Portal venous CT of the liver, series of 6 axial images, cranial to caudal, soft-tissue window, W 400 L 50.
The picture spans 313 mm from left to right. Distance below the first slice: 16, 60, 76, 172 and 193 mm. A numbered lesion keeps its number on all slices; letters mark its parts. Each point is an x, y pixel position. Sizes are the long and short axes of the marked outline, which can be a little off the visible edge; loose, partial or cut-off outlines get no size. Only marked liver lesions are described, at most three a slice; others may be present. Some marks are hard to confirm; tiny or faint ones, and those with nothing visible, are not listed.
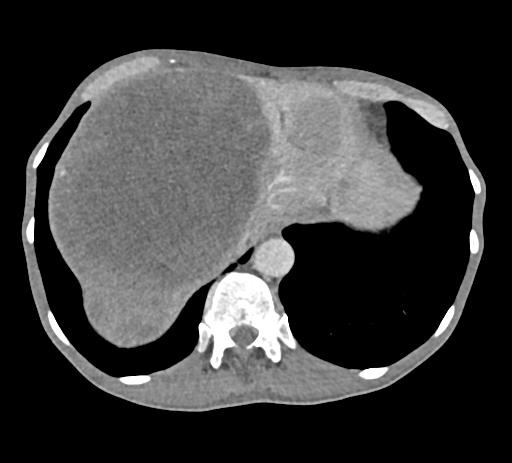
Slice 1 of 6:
There are three marked areas on this slice; they are parts of two liver lesions. (1) 177 x 120 mm ovoid hypoattenuating mass lesion in the liver, subcapsular, at (156, 187). (2a) Hypoattenuating part in the left lobe, at (316, 133). (2b) 11 x 8 mm oval hypoattenuating part in the left hepatic lobe, at (344, 185). Lesion 1 is hypoattenuating to the liver parenchyma by about 70 HU (40 versus 110 HU). It is partially enhancing, ranging from about 20 to 70 HU.
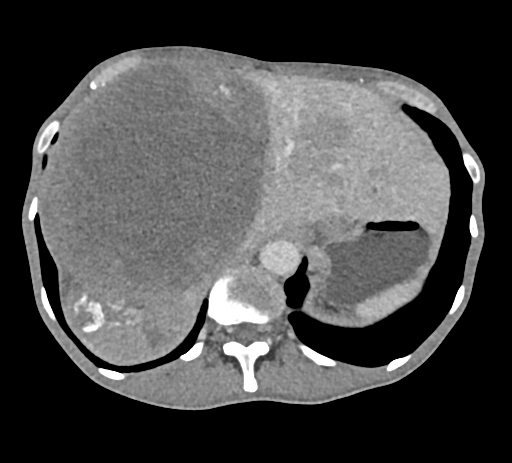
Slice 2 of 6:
This slice shows two marked liver lesions. (1) 187 x 124 mm oval hypoattenuating mass in the liver, at (160, 181). (2) Lobulated hypoattenuating mass, in the left lobe, at (319, 137). Lesion 1's attenuation is about 40 HU; the adjacent liver is about 100 HU. Its attenuation is heterogeneous, from about 20 to 80 HU.
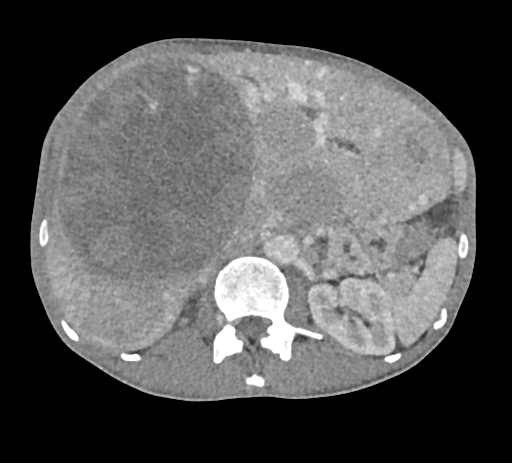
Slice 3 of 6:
This slice shows three marked areas, which belong to two liver lesions. (1a) Large hypoattenuating part, in the liver, at (155, 182). (1b) Large hypoattenuating part mostly in the left hepatic lobe, at (302, 191). (3) Mildly hypoattenuating mass lesion, in the left lobe, at (412, 149). Part 1a's attenuation is about 45 HU; the adjacent liver is about 90 HU. It enhances only in part, measuring from about 20 to 75 HU.
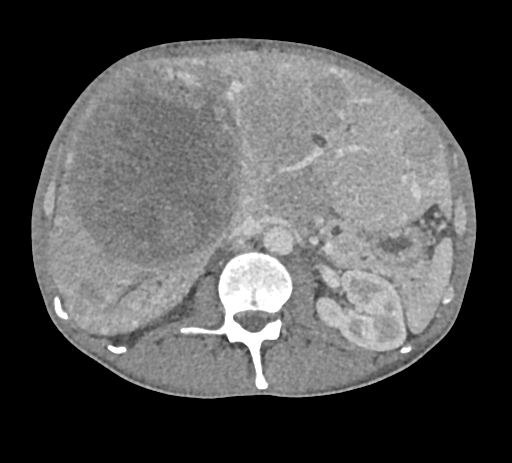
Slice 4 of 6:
This slice shows five marked areas, which belong to three liver lesions. (1a) Round poorly enhancing, hypoattenuating part, 130 x 108 mm, in the liver, at (152, 179). (1b) 70 x 59 mm hypoattenuating part in the left lobe, at (279, 120). (1c) Hypoattenuating part, 42 x 32 mm, in the liver, at (300, 196). Part 1a measures about 45 HU against about 95 HU in the liver around it.
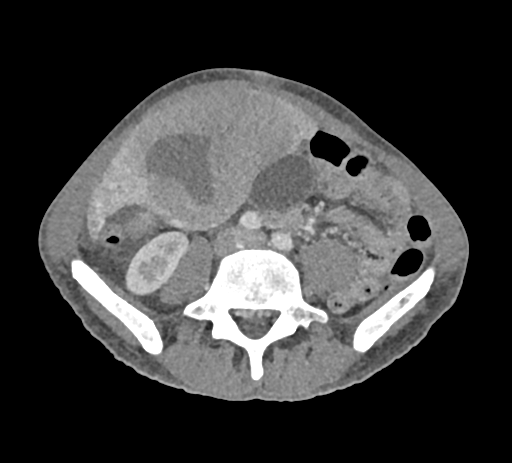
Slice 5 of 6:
(4) An oval hypoattenuating mass is seen in the liver; it measures about 104 x 74 mm on this slice. It is hypoattenuating to the liver parenchyma by about 30 HU (75 versus 105 HU). It enhances only in part, measuring from about 30 to 95 HU.
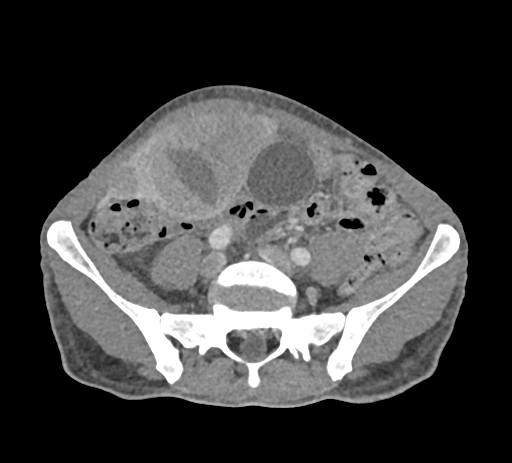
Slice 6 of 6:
Two focal liver lesions are marked on this slice. (4) 78 x 59 mm ovoid mass lesion in the liver, at (196, 165). (5) 19 x 16 mm rounded hypoattenuating lesion in the right liver lobe, at (123, 180). Lesion 4 enhances only in part, measuring from about 30 to 95 HU.
Impression: Six marked liver lesions are seen on these slices in both lobes.